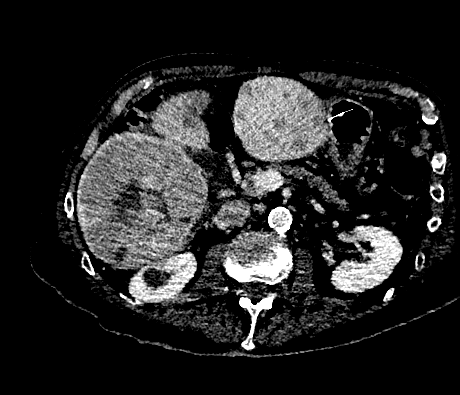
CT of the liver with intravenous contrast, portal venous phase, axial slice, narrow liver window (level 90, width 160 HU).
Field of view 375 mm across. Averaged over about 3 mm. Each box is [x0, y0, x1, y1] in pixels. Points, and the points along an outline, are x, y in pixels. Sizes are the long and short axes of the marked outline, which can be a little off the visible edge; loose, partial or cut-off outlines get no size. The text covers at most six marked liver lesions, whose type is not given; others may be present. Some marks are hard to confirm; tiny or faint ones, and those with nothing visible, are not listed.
Description: At least three marked liver lesions are seen on this slice. (1) Round hypoattenuating mass, 109 by 102 mm, mainly in the right lobe, outline 126,133 146,134 180,150 191,162 201,188 200,211 191,232 173,248 147,259 124,256 121,260 115,260 112,251 104,255 98,254 86,234 90,225 82,210 83,168 93,154 114,138. (2) 32 by 14 mm hypoattenuating lesion in the liver, outline 201,94 207,96 208,102 200,110 196,125 193,128 185,128 182,123 184,110 190,102. (3) Hypoattenuating focal lesion in the left hepatic lobe, at (278, 123). Lesion 1 is hypoattenuating to the liver parenchyma by about 25 HU (85 versus 110 HU). It shows heterogeneous contrast enhancement, from about 40 to 115 HU.
Impression: Multiple liver lesions in both lobes, up to 10.9 cm here. All are hypoattenuating to the liver.